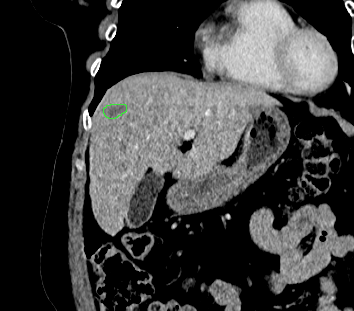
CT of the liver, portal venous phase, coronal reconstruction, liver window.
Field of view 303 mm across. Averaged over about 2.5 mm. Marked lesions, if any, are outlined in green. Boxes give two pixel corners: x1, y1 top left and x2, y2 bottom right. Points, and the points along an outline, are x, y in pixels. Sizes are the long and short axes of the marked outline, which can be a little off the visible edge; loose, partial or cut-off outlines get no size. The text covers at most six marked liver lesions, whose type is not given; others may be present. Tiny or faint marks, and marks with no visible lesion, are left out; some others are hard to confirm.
This plane shows an ovoid poorly enhancing, hypoattenuating lesion in the right hepatic lobe, about 1.9 x 1.1 cm. Its attenuation is about 45 HU; the adjacent liver is about 75 HU.